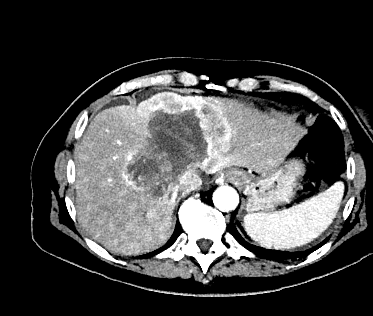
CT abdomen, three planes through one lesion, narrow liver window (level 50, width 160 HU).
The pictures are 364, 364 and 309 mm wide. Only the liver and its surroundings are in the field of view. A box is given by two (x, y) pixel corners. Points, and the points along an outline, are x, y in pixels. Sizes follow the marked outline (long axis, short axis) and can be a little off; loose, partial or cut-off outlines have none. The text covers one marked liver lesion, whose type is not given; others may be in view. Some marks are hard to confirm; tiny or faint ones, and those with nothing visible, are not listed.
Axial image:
Large heterogeneous mass lesion in the liver. Its attenuation is heterogeneous, from about 20 to 120 HU. It could be a cluster of lesions or two adjacent lesions that have merged. Location on the image: (183, 132).
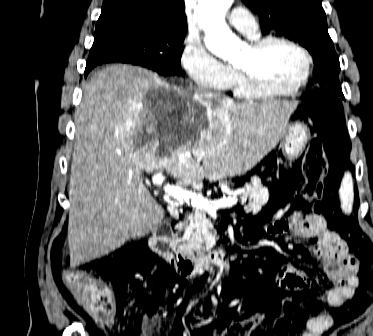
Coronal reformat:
Location on the image: (174, 120).
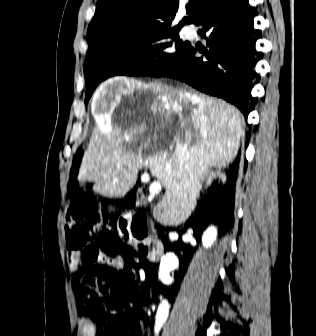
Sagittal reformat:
111 by 69 mm overall. Its outline runs through (116, 78) (126, 78) (139, 86) (152, 86) (178, 100) (195, 102) (195, 122) (200, 135) (197, 144) (188, 146) (177, 142) (169, 159) (142, 159) (136, 153) (125, 151) (123, 143) (126, 137) (118, 128) (100, 132) (105, 123) (99, 122) (97, 115) (93, 114) (98, 88).
Impression: Large heterogeneous mass lesion in the liver.